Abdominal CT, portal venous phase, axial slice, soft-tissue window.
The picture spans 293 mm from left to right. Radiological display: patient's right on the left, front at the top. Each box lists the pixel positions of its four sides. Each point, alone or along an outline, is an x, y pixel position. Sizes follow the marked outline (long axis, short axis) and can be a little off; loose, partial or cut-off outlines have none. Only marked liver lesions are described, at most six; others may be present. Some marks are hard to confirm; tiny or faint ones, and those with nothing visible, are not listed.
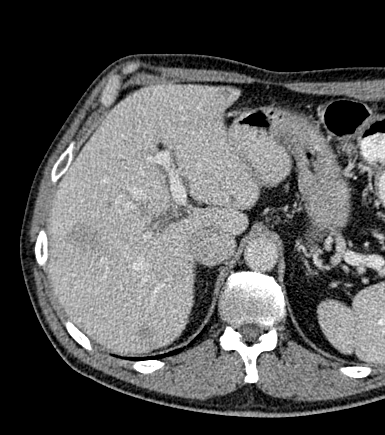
Description: This slice shows at least three marked liver lesions. (1) 25 by 17 mm hypoattenuating lesion in the right hepatic lobe, outline (77, 224) (85, 224) (97, 232) (97, 248) (92, 250) (87, 247) (84, 249) (79, 244) (69, 240) (68, 233). (2) 13 by 12 mm hypoattenuating focal lesion in the right liver lobe, posteriorly, outline (143, 325) (152, 328) (153, 334) (150, 338) (142, 339) (137, 334) (138, 329). (3) 6 mm hypoattenuating focal lesion in the left lobe, within left=229, top=195, right=235, bottom=202. At this size, lesion 3 is too small to characterize. Lesion 1 is hypoattenuating to the liver parenchyma by about 30 HU (80 versus 110 HU).
Impression: Multiple liver lesions in both lobes, up to 2.5 cm here. All are hypoattenuating to the liver.